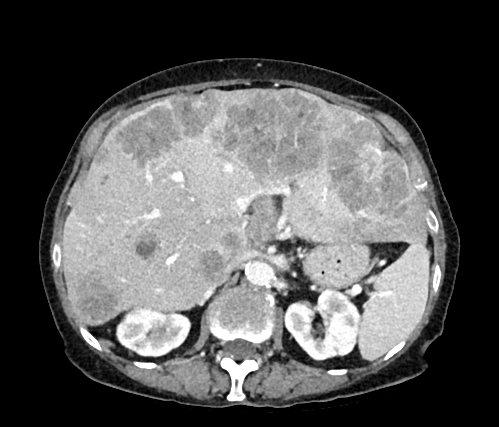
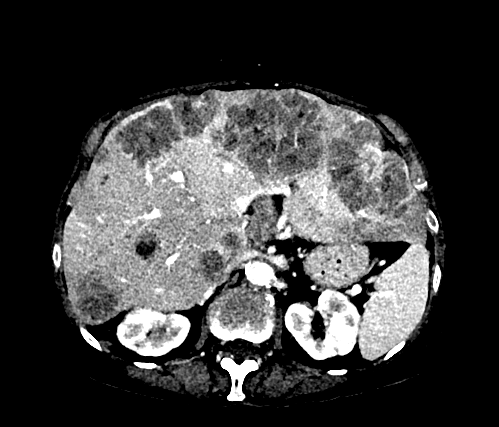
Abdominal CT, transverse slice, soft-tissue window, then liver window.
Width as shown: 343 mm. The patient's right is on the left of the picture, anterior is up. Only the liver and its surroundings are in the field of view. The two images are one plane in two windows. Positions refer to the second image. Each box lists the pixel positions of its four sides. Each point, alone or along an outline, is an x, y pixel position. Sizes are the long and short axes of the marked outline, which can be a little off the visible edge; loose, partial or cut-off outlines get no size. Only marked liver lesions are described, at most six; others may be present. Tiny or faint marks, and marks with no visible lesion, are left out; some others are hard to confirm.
FINDINGS: This slice shows six marked areas, which belong to two liver lesions. (1a) Hypoattenuating part mostly in the left hepatic lobe, 14.8 x 6.4 cm overall, within left=214, top=91, right=409, bottom=238. (1b) 7.4 x 3.2 cm hypoattenuating part in the liver, outline (205, 95) (211, 95) (217, 101) (217, 109) (212, 120) (199, 134) (193, 136) (182, 135) (168, 149) (162, 151) (145, 164) (140, 164) (135, 158) (125, 152) (117, 141) (117, 133) (122, 127) (131, 120) (144, 114) (154, 107) (168, 106) (170, 102) (178, 96) (196, 98). (2) 3.3 x 2.7 cm hypoattenuating lesion in the right liver lobe, toward the back, within left=76, top=275, right=118, bottom=321. (1c) Hypoattenuating part, 1.9 x 1.6 cm, in the right lobe, within left=136, top=232, right=158, bottom=258. (1d) 1.9 x 1.6 cm hypoattenuating part in the liver, within left=201, top=252, right=223, bottom=279. (1e) Round hypoattenuating part, 1.4 x 1.2 cm, in the liver, within left=223, top=232, right=240, bottom=251. Part 1a is hypoattenuating to the liver parenchyma by about 35 HU (100 versus 135 HU). It is heterogeneous, ranging from about 70 to 140 HU. It could be a cluster of lesions or two adjacent lesions that have merged.
Impression: Multiple liver lesions in both lobes, up to 14.8 cm here. All are hypoattenuating to the liver.